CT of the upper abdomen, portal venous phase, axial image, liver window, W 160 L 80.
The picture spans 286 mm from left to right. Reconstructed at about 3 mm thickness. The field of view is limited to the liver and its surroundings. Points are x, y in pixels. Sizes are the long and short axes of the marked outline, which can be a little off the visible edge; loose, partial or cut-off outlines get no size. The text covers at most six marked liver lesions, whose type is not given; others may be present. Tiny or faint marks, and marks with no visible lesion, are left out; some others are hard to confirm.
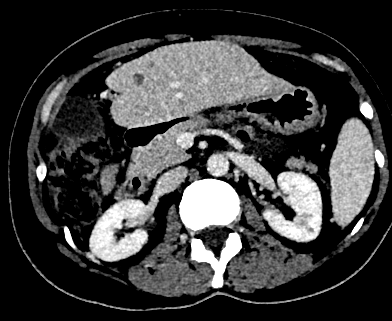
Description: There is a hypoattenuating focal lesion in the liver, measuring about 8 mm. Position: (138, 78).
Summary: Hypoattenuating focal lesion, 8 mm, in the liver.